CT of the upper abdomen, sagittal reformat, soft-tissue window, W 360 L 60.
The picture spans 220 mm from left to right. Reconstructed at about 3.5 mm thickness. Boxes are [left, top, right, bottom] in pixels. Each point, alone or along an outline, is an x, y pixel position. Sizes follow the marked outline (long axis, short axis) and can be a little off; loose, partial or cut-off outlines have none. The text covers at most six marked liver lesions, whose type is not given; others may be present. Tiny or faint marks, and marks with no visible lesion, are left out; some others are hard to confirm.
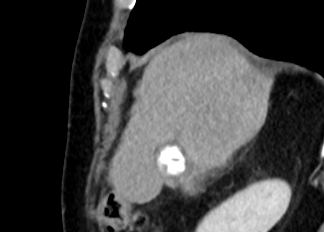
Description: This plane shows a hyperattenuating mass in the right lobe. Its attenuation is about 220 HU; the adjacent liver is about 95 HU. It is heterogeneous. A markedly hyperattenuating focus of over 500 HU lies within it at (169, 153). It lies at (173, 161).
Conclusion: Hyperattenuating mass in the right lobe on this plane.